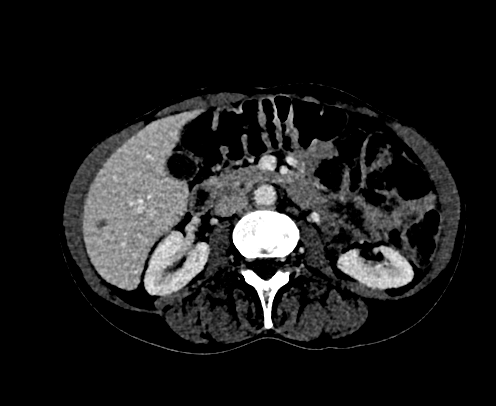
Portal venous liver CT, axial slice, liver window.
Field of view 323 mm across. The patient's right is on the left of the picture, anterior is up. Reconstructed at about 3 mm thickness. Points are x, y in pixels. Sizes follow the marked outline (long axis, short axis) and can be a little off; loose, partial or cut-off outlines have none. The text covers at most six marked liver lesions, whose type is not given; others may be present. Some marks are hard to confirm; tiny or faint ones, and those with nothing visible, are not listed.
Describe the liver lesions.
There is a hypoattenuating lesion in the right liver lobe, measuring about 7 x 5 mm. At this size it is too small to characterize.
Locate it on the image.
Location on the image: (102, 223).